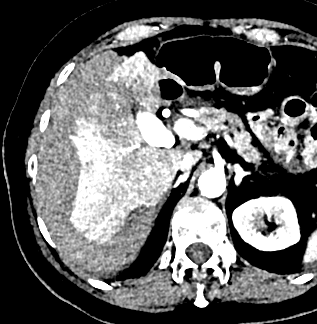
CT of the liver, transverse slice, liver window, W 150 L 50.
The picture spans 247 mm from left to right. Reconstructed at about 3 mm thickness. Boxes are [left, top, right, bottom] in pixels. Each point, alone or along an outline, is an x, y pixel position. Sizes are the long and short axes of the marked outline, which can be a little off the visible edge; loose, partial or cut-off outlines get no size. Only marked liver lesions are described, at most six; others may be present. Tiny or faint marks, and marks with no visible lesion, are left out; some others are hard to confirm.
This slice shows a mass lesion in the liver. Location on the image: (121, 131).